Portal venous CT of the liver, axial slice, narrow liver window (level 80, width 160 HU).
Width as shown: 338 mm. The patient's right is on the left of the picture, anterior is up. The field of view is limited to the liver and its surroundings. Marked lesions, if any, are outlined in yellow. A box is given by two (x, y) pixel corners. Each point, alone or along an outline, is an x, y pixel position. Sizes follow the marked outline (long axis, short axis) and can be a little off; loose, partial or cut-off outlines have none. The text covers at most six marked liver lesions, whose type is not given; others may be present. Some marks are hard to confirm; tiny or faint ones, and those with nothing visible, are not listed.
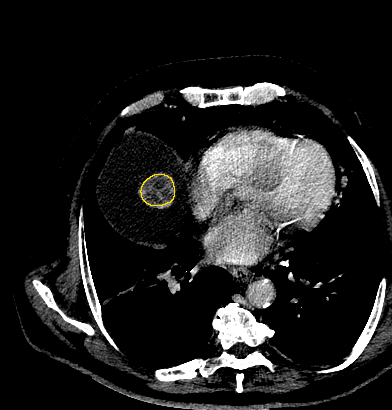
Round hypoattenuating, poorly enhancing focal lesion in the liver, about 2.9 x 2.6 cm. Its attenuation is about 40 HU; the adjacent liver is about 85 HU.